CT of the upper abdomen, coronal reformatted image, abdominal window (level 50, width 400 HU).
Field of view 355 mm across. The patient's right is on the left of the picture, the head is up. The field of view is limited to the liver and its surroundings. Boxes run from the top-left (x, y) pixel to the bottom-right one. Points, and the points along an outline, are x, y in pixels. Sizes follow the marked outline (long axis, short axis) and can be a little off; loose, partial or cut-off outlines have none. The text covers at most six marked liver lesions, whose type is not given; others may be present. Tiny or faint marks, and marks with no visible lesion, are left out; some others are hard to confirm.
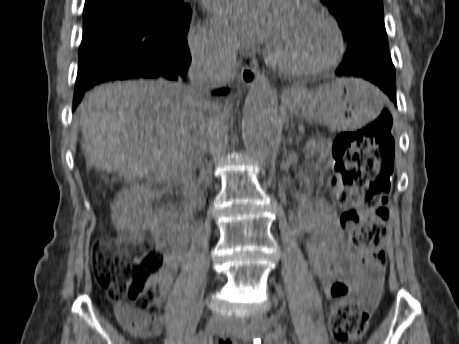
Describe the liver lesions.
Large mass in the right hepatic lobe.
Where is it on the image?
It lies at (155, 123).